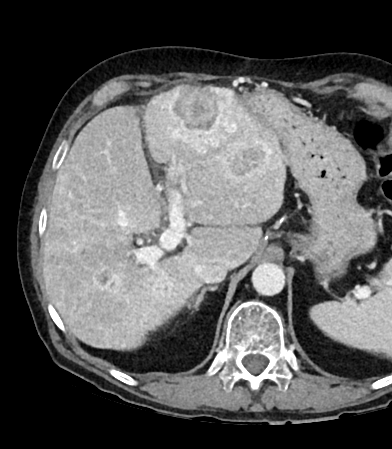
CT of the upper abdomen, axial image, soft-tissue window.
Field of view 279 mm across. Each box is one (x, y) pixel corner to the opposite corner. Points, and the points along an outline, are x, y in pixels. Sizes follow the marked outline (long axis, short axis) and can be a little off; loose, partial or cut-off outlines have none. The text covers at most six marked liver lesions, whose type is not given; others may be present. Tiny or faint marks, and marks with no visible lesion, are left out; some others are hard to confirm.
At least three marked liver lesions are seen on this slice. (1) 35 x 32 mm hypoattenuating lesion in the left liver lobe, within (173, 88) to (219, 129). (2) Lesion, 26 x 17 mm, in the left liver lobe, within (229, 147) to (262, 175). (3) Hypoattenuating focal lesion, 9 mm, in the right hepatic lobe, within (98, 272) to (108, 284). Lesion 1 is hypoattenuating to the liver parenchyma by about 40 HU (115 versus 155 HU). Its attenuation is heterogeneous, from about 80 to 140 HU.